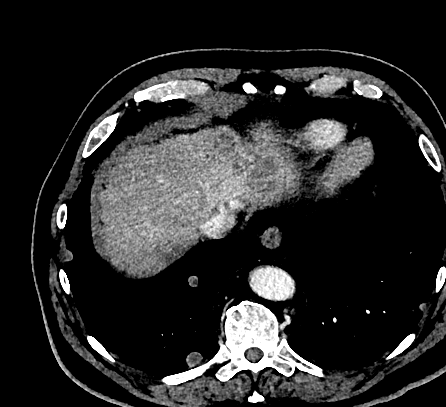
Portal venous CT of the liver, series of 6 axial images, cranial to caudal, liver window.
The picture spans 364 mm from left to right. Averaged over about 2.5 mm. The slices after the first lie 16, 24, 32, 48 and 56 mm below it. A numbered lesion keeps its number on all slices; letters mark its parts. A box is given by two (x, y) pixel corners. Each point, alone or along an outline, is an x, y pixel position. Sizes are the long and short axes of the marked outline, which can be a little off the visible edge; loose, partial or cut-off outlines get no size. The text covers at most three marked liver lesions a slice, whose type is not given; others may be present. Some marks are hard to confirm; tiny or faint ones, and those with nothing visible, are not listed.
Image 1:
(1) Lesion with heterogeneous contrast enhancement in the left liver lobe. Position: (224, 146).
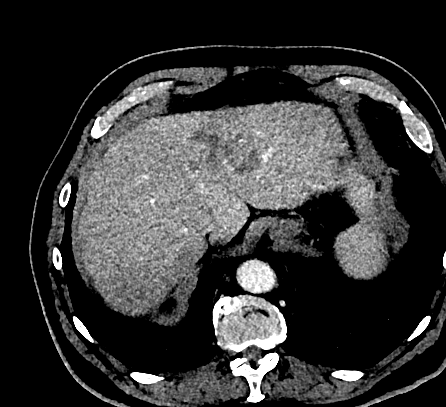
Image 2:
(1) A large slightly hypoattenuating lesion is seen in the left hepatic lobe. Its attenuation is about 70 HU; the adjacent liver is about 85 HU. It could be a cluster of lesions or two adjacent lesions that have merged. Location on the image: (220, 147).
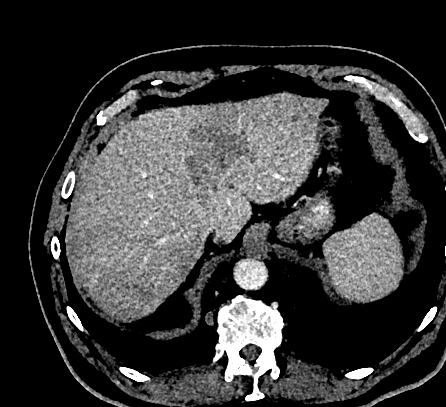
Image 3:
At least two marked liver lesions are seen on this slice. (1) Lobulated hypoattenuating mass mostly in the left hepatic lobe, 6.4 x 5.7 cm overall, within (185, 111)-(254, 188). (2) 0.6 cm hypoattenuating focal lesion in the left lobe, within (291, 115)-(297, 121). Lesion 1 measures about 65 HU against about 85 HU in the liver around it. Its outline is notched, as when neighboring lesions touch.
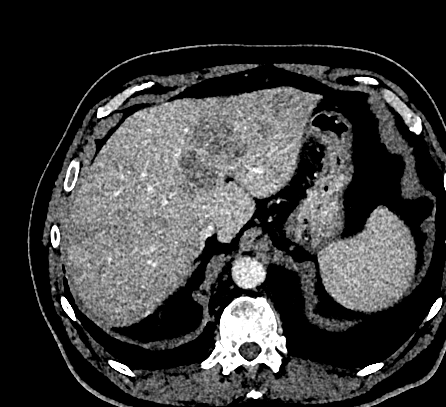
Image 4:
(1) There is a hypoattenuating lesion mainly in the left lobe, measuring about 6.5 x 4.9 cm. It measures about 65 HU against about 85 HU in the liver around it. Position: (179, 115)-(248, 190).
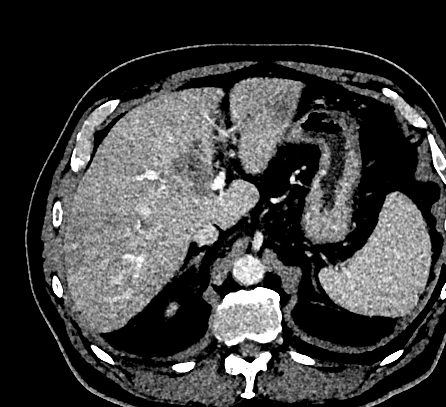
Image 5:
This slice shows three marked liver lesions. (1) Poorly enhancing, hypoattenuating mass lesion, 4.6 x 3.1 cm, in the liver, within (172, 140)-(213, 195). (2) Hypoattenuating focal lesion, in the left hepatic lobe, subcapsular, at (282, 108). (3) Hypoattenuating focal lesion, 0.4 cm, in the right hepatic lobe, within (142, 223)-(146, 226). Lesion 3 is too small to characterize. Lesion 1's attenuation is about 60 HU; the adjacent liver is about 90 HU.
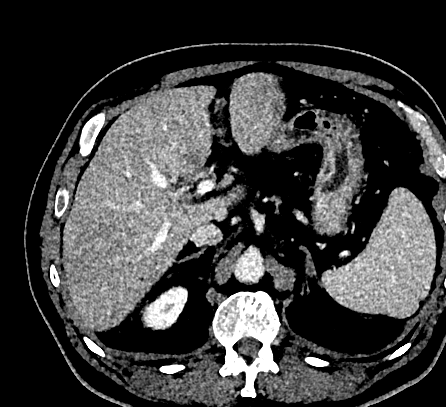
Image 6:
Two marked liver lesions are seen on this slice. (1) Round hypoattenuating lesion in the liver, at (193, 160). This slice passes near its lower end. (2) Hypoattenuating focal lesion in the left liver lobe, subcapsular, at (279, 106). This slice passes near its lower end. Lesion 1 measures about 65 HU against about 85 HU in the liver around it.
IMPRESSION: Three marked liver lesions are seen on these slices in both lobes.